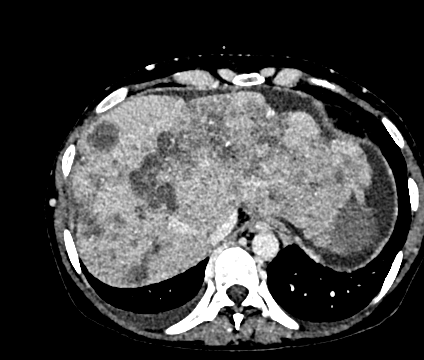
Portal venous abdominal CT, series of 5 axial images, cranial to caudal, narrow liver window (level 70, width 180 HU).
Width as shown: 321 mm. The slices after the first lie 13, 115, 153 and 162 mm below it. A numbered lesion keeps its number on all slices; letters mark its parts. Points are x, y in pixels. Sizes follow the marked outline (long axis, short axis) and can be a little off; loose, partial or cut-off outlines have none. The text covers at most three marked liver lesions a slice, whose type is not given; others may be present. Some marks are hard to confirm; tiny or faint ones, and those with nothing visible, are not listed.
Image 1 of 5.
There are at least eight marked areas on this slice; they are parts of at least three liver lesions. (1a) Large hypoattenuating part, in the liver, at (253, 145). (1b) Hypoattenuating, poorly enhancing part, 46 by 17 mm overall, in the right lobe, posteriorly, subcapsular, at (139, 274). (2) Poorly enhancing, hypoattenuating lesion, 25 by 22 mm, in the right liver lobe, at (105, 135). Part 1a is hypoattenuating to the liver parenchyma by about 25 HU (75 versus 100 HU). It enhances unevenly, from about 40 to 105 HU.
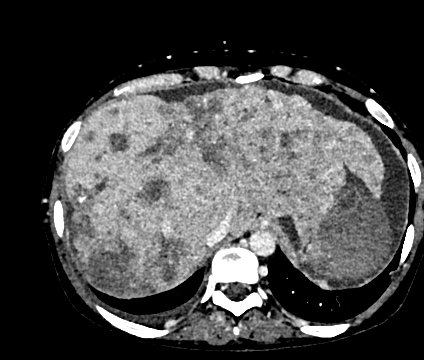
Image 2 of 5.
This slice shows at least ten marked areas, which belong to at least five liver lesions. (1a) Large slightly hypoattenuating part mostly in the left hepatic lobe, at (274, 156). (1b) Large poorly enhancing, hypoattenuating part, in the right lobe, subcapsular, at (119, 269). (1c) Hypoattenuating part mainly in the right lobe, at (155, 191). Part 1a's attenuation is about 80 HU; the adjacent liver is about 95 HU. It enhances unevenly, from about 50 to 105 HU.
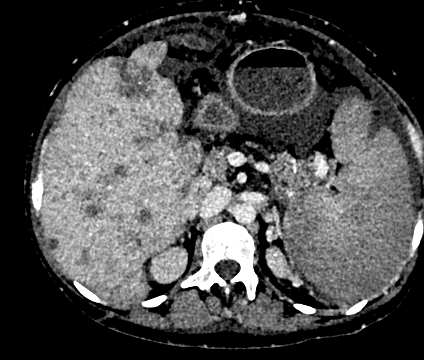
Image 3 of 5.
This slice shows eight marked areas, which belong to six liver lesions. (1a) Hypoattenuating, poorly enhancing part, in the liver, at (135, 80). This slice passes near its lower end. (1b) Hypoattenuating part in the right lobe, at (93, 202). It is larger on the slices above. (3) Hypoattenuating lesion, in the liver, at (153, 130). Part 1a is hypoattenuating to the liver parenchyma by about 40 HU (55 versus 95 HU).
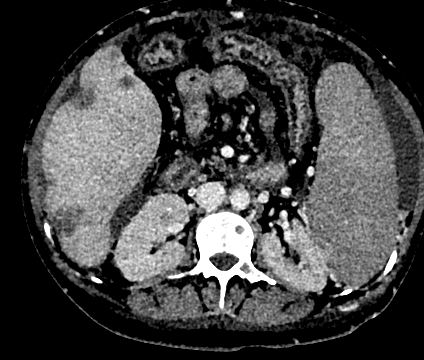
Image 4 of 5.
There are four marked areas on this slice; they are parts of three liver lesions. (4) Rounded hypoattenuating, poorly enhancing lesion, 28 by 24 mm, in the right hepatic lobe, at (65, 220). (5a) 22 by 18 mm poorly enhancing, hypoattenuating part in the right hepatic lobe, toward the front, at (85, 96). (5b) Poorly enhancing, hypoattenuating part, 12 by 10 mm, in the liver, at (126, 82). Lesion 4 is hypoattenuating to the liver parenchyma by about 40 HU (50 versus 90 HU).
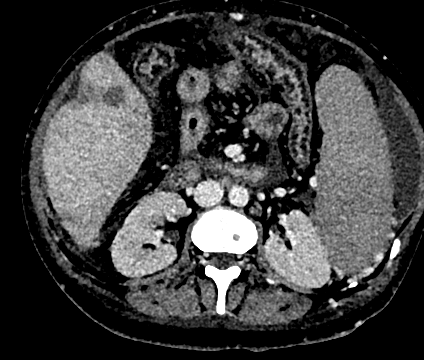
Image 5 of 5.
This slice shows two marked liver lesions. (5) Lobulated hypoattenuating, poorly enhancing lesion, mostly in the right hepatic lobe, at (115, 96). (4) Hypoattenuating focal lesion, in the right lobe, at (65, 218). Lesion 5 is hypoattenuating to the liver parenchyma by about 40 HU (55 versus 95 HU). Its outline is notched, as when neighboring lesions touch.
IMPRESSION: More than 15 liver lesions are marked in the scan in both lobes.